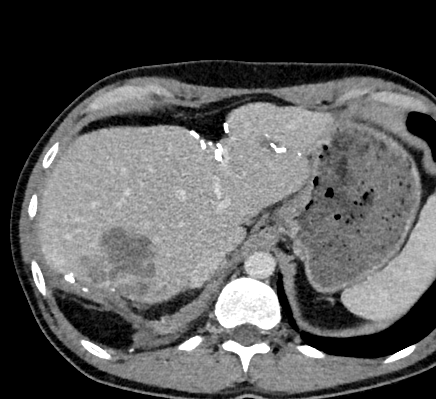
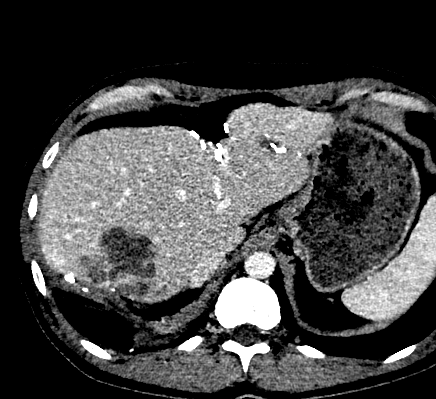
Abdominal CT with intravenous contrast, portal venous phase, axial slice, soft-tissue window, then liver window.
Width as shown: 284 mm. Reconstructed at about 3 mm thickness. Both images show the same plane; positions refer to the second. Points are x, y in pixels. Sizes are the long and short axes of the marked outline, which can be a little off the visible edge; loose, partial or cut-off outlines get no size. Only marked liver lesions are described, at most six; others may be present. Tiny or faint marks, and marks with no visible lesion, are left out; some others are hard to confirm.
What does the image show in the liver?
There is a hypoattenuating mass lesion in the right hepatic lobe, posteriorly, measuring about 50 x 44 mm.
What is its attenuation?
It measures about 55 HU against about 110 HU in the liver around it. It is partially enhancing, ranging from about 30 to 100 HU.